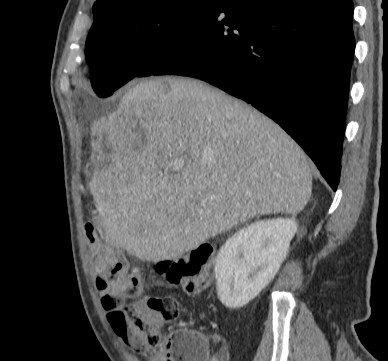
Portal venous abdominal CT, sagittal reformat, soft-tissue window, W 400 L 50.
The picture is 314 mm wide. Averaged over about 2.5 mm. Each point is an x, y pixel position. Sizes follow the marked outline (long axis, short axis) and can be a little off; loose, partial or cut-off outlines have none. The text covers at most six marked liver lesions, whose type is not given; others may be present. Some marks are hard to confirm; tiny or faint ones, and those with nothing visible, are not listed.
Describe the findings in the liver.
At least two marked liver lesions are seen on this plane. (1) Lobulated hypoattenuating lesion, in the liver, at (121, 136). (2) 1.0 x 0.8 cm hypoattenuating, poorly enhancing lesion in the liver, at (165, 86).
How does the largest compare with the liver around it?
Lesion 1 is hypoattenuating to the liver parenchyma by about 20 HU (55 versus 75 HU). It may consist of adjoining lesions.